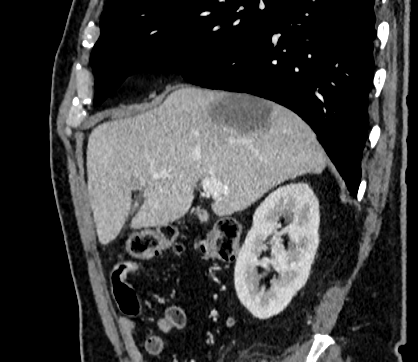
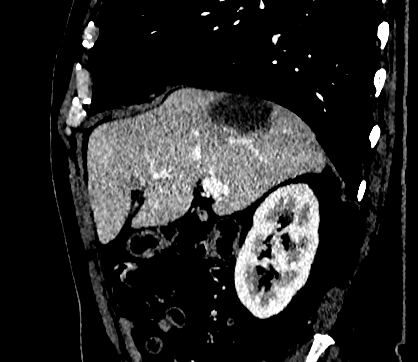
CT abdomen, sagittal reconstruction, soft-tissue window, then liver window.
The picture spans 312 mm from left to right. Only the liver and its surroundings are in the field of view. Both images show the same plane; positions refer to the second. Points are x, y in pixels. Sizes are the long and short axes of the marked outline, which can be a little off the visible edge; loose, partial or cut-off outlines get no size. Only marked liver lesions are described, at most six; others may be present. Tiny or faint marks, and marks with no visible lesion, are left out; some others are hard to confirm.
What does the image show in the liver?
There is an oval hypoattenuating lesion in the right hepatic lobe, subcapsular, measuring about 48 x 30 mm.
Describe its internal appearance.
Its attenuation is about 30 HU; the adjacent liver is about 90 HU.